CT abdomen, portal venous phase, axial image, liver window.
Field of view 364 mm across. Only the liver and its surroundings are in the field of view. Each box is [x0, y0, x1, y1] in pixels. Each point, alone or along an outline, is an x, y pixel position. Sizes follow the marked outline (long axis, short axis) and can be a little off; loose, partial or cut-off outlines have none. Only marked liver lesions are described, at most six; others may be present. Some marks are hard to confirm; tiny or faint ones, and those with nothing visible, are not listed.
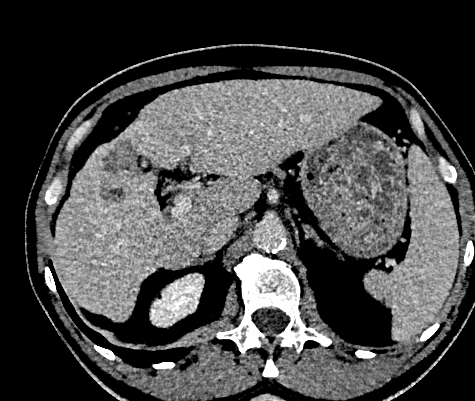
FINDINGS: This slice shows two marked areas that join into one lesion outside it. (1a) Rounded hypoattenuating part in the right lobe, at (118, 160). This slice passes near its lower end. (1b) Oval hypoattenuating, poorly enhancing part in the right liver lobe, at (113, 194). It is larger on the slices above. Part 1a's attenuation is about 60 HU; the adjacent liver is about 90 HU.